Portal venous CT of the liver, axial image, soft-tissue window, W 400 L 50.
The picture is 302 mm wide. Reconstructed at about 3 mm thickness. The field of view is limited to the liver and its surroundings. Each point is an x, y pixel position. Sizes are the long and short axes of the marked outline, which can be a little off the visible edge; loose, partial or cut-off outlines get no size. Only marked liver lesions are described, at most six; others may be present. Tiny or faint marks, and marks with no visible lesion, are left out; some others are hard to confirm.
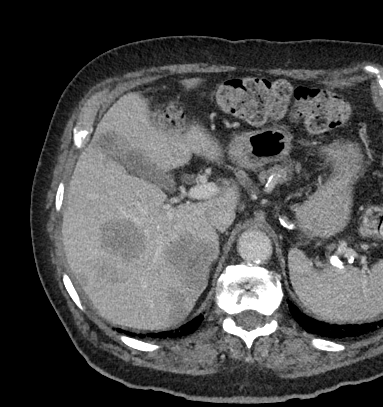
On this image: There are three marked areas on this slice; they are parts of two liver lesions. (1a) Lobulated hypoattenuating, poorly enhancing part, 72 by 42 mm overall, mostly in the right hepatic lobe, subcapsular, at (189, 258). (1b) Lobulated hypoattenuating part, 52 by 36 mm overall, in the right hepatic lobe, at (122, 240). (2) Poorly enhancing, hypoattenuating lesion, in the right lobe, anteriorly, at (116, 151). It is larger on the slices above. Part 1a measures about 60 HU against about 100 HU in the liver around it. It may consist of adjoining lesions.
Conclusion: Multiple liver lesions in the right lobe, up to 7.2 cm here. All are hypoattenuating to the liver.